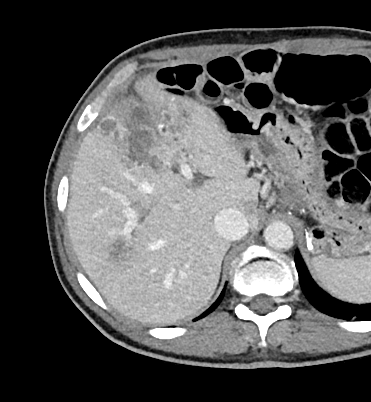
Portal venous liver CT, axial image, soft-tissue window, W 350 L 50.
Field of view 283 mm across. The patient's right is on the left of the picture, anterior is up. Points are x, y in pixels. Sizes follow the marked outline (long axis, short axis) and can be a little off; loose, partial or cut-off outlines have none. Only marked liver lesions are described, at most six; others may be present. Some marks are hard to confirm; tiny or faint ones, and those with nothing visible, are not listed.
This slice shows three marked liver lesions. (1) Large lobulated hypoattenuating mass mostly in the right hepatic lobe, at (142, 132). (2) 1.9 x 1.7 cm hypoattenuating lesion in the right lobe, at (120, 251). (3) 0.8 cm hypoattenuating lesion in the liver, at (251, 206). Lesion 1 measures about 70 HU against about 115 HU in the liver around it. It shows heterogeneous contrast enhancement, from about 40 to 120 HU. It may consist of adjoining lesions.